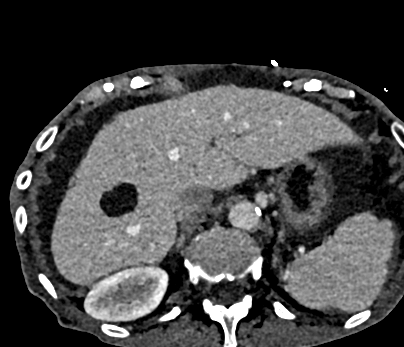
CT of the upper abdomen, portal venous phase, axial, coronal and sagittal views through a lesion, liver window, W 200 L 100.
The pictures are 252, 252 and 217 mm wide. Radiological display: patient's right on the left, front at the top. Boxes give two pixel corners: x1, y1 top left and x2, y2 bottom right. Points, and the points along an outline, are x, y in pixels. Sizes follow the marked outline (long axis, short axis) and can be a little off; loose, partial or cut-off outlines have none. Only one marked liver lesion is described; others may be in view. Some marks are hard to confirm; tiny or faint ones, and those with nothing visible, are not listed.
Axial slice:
There is a hypoattenuating focal lesion in the right liver lobe, measuring about 23 x 18 mm. Its attenuation is about 15 HU; the adjacent liver is about 110 HU. It is well defined. Location on the image: x1=102 y1=184 x2=135 y2=215.
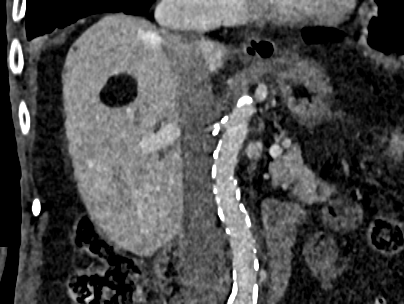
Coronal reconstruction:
23 x 19 mm. Position: x1=101 y1=74 x2=135 y2=106.
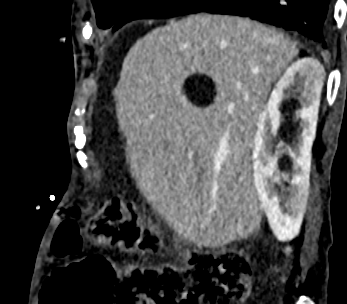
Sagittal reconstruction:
22 x 19 mm. Its bounding box is x1=184 y1=74 x2=215 y2=106.
IMPRESSION: The lesion spans 22 mm transverse, 21 mm anteroposterior and 21 mm craniocaudal, volume about 4.6 mL.